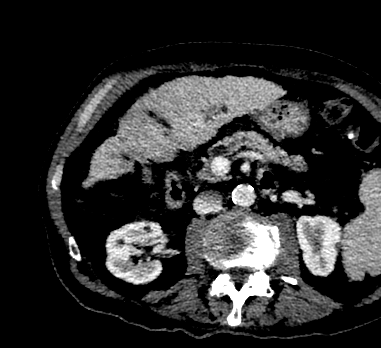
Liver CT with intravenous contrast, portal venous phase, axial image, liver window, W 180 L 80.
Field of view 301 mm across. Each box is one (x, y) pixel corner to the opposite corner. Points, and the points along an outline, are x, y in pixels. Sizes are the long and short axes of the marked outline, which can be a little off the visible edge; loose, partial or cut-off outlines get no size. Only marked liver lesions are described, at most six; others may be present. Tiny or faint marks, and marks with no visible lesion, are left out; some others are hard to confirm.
FINDINGS: A hypoattenuating lesion is seen in the left liver lobe. Its attenuation is about 65 HU; the adjacent liver is about 100 HU. Position: (215, 111).
Conclusion: Hypoattenuating lesion in the left liver lobe.